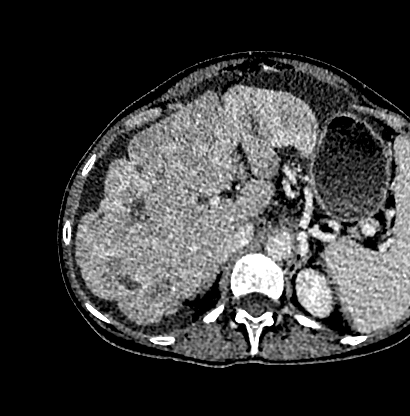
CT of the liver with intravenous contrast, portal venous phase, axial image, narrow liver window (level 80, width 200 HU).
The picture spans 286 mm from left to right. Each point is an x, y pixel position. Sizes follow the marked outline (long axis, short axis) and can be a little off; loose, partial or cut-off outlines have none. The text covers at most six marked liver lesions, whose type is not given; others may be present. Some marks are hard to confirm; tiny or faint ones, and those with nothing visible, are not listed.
This slice shows at least five marked areas, which belong to at least four liver lesions. (1a) Lobulated hypoattenuating part in the right hepatic lobe, at (141, 212). (2) Hypoattenuating lesion in the right lobe, posteriorly, at (113, 279). (3) Hypoattenuating lesion in the right liver lobe, toward the back, at (162, 290). (1b) Hypoattenuating part in the right lobe, at (161, 177). (4) 4 mm hypoattenuating lesion in the right lobe, at (139, 167). At this size, lesion 4 is too small to characterize. Part 1a measures about 80 HU against about 100 HU in the liver around it. It is partially enhancing, ranging from about 30 to 110 HU. Its outline is notched, as when neighboring lesions touch.